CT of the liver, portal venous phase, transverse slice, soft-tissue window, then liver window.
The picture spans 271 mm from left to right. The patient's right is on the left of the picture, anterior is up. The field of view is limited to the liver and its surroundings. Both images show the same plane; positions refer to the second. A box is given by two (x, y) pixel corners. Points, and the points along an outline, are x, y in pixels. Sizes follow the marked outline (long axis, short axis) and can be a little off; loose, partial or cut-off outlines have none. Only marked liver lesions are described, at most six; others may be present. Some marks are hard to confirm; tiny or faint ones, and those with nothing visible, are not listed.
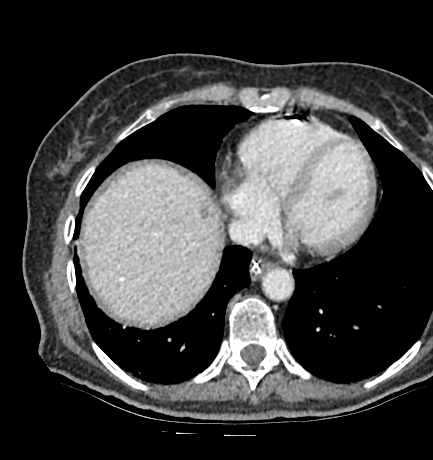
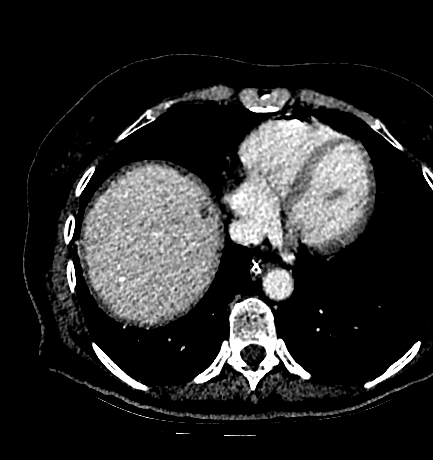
On this image: There is a hypoattenuating focal lesion in the liver. This slice passes near its upper end. It lies at (204, 211).
Summary: Hypoattenuating focal lesion in the liver.